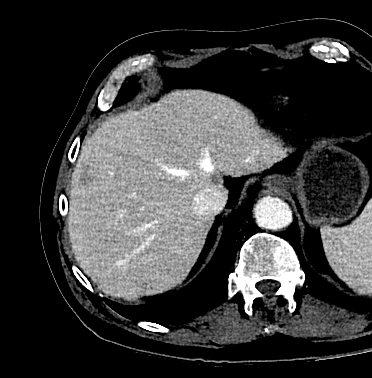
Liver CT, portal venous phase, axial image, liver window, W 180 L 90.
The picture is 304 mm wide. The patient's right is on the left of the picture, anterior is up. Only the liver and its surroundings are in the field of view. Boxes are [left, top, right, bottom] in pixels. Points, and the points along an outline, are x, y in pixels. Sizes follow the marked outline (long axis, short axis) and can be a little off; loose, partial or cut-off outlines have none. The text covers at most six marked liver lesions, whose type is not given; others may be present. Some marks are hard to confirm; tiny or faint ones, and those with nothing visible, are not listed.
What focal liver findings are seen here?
A round hypoattenuating lesion is seen in the right lobe. This slice passes near its upper end.
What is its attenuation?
It is hypoattenuating to the liver parenchyma by about 25 HU (90 versus 115 HU).
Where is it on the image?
Position: (86, 177).